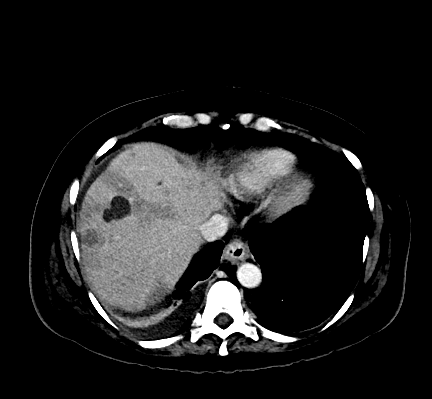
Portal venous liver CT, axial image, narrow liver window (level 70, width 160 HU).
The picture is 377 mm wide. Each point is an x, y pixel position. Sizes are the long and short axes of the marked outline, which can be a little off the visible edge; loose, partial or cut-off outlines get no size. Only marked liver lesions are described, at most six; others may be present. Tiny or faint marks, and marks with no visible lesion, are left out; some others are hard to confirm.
One marked liver lesion appears as at least two separate parts on this slice. (1a) Oval hypoattenuating part in the right lobe, at (119, 207). It is larger on the slices below. (1b) Round hypoattenuating part, in the right lobe, at (90, 237). It is larger on the slices below. Part 1a is hypoattenuating to the liver parenchyma by about 65 HU (10 versus 75 HU). Its margin is well defined.